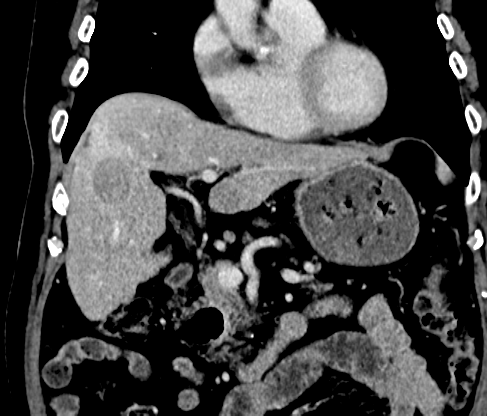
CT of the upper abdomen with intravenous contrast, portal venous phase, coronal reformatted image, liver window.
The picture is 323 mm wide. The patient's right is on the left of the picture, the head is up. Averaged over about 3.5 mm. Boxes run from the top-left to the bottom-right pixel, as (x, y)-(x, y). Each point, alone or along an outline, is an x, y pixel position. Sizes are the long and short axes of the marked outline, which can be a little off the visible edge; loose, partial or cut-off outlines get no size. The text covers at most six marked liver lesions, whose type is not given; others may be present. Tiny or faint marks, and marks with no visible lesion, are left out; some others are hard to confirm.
Rounded mildly hypoattenuating lesion in the right liver lobe, about 30 x 26 mm. It measures about 85 HU against about 100 HU in the liver around it. It lies within (93, 158)-(130, 201).